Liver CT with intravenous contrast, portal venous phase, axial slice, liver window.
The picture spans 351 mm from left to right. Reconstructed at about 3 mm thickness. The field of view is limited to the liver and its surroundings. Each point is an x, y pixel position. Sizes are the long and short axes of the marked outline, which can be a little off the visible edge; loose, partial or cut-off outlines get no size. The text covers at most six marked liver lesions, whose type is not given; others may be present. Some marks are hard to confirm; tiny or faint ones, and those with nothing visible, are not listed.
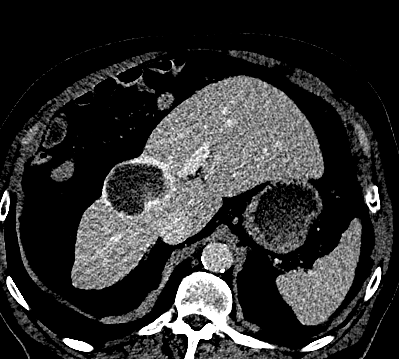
{"findings": "There is a hypoattenuating, poorly enhancing mass in the liver, measuring about 54 x 45 mm.", "appearance": "It measures about 45 HU against about 120 HU in the liver around it. It is well circumscribed.", "impression": "Hypoattenuating, poorly enhancing mass in the liver, up to 5.4 cm here."}